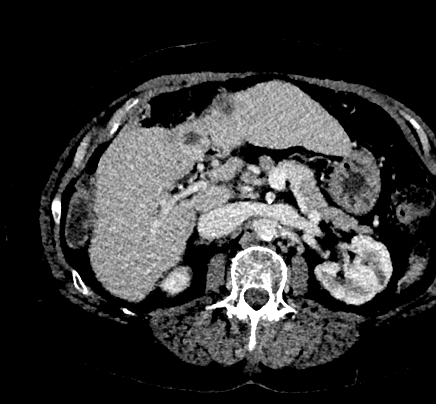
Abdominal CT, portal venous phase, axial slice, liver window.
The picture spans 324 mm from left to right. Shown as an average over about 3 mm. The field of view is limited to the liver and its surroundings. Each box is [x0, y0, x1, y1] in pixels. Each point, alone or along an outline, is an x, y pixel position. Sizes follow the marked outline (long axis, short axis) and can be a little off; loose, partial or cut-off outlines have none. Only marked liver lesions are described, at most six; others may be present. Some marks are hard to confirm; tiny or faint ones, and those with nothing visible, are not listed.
Description: Two focal liver lesions are marked on this slice. (1) 16 x 13 mm hypoattenuating, poorly enhancing lesion in the left hepatic lobe, outline 219,97 227,97 233,102 234,108 229,115 224,115 217,108 216,100. (2) Rounded hypoattenuating, poorly enhancing lesion, 13 x 11 mm, in the liver, outline 189,130 194,130 200,136 197,143 187,144 184,142 183,136. Lesion 1's attenuation is about 55 HU; the adjacent liver is about 105 HU.
Impression: Two liver lesions, the largest 1.6 cm on this slice.